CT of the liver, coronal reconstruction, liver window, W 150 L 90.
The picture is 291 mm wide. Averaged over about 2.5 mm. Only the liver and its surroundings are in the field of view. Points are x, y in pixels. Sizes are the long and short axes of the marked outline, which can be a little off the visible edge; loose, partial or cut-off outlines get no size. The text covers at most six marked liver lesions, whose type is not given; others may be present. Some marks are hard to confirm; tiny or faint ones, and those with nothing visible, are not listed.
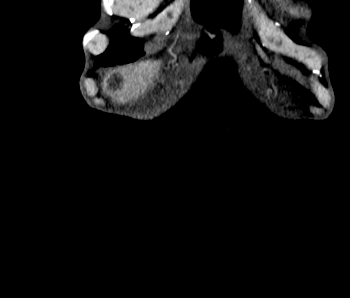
This plane shows a hypoattenuating focal lesion in the liver, about 16 x 14 mm. It measures about 50 HU against about 90 HU in the liver around it.